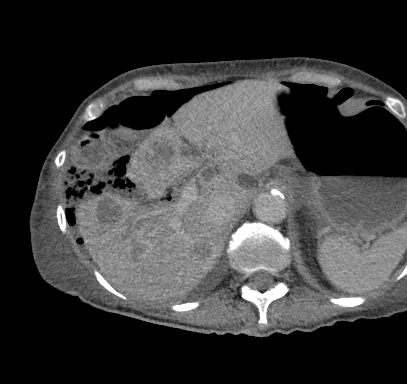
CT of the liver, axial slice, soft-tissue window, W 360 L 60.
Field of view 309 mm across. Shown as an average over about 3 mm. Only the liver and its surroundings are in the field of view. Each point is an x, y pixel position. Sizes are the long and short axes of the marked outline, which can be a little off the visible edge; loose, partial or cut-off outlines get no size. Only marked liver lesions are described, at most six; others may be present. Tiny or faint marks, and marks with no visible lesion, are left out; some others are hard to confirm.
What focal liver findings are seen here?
There are six marked areas on this slice; they are parts of five liver lesions. (1a) 27 by 22 mm hypoattenuating part mostly in the right hepatic lobe, at (160, 152). (2) 22 by 19 mm hypoattenuating lesion in the right liver lobe, at (109, 213). (3) Rounded hypoattenuating lesion in the right liver lobe, at (202, 250). This slice passes near its upper end. (4) 15 by 10 mm oval hypoattenuating focal lesion in the liver, at (246, 181). (5) Hypoattenuating focal lesion, 10 by 8 mm, in the right lobe, at (138, 249). (1b) Hypoattenuating part, in the liver, at (192, 151).
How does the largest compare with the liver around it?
Part 1a measures about 45 HU against about 70 HU in the liver around it.